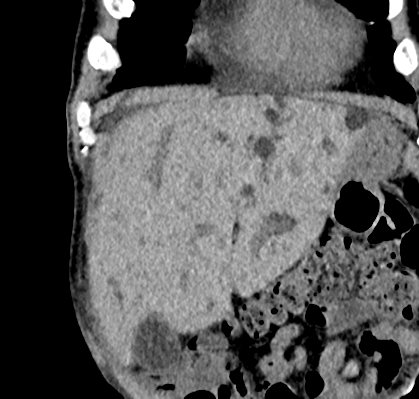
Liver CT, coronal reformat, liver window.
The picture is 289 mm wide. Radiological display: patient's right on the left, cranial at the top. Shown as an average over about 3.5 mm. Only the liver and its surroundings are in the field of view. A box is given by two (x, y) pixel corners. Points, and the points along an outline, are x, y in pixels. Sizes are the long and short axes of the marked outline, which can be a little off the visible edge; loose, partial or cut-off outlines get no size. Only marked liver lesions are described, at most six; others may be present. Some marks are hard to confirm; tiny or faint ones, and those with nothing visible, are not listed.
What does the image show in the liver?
This plane shows seven marked areas, which belong to four liver lesions. (1a) Hypoattenuating part in the left hepatic lobe, at (280, 222). (2) Round hypoattenuating focal lesion, 2.1 x 1.8 cm, in the left lobe, outline (350, 106) (361, 106) (371, 110) (372, 118) (368, 124) (354, 131) (349, 130) (345, 122) (345, 116) (347, 109). (1b) Hypoattenuating part, in the left lobe, at (274, 115). (1c) Rounded hypoattenuating part, 1.9 x 1.7 cm, in the left lobe, outline (259, 136) (273, 136) (275, 151) (272, 159) (262, 159) (253, 150) (254, 139) (258, 138). (1d) 1.0 x 0.9 cm hypoattenuating part in the left lobe, outline (245, 186) (252, 187) (252, 198) (248, 199) (242, 195) (241, 191). (3) Hypoattenuating lesion, 0.6 x 0.4 cm, in the left liver lobe, outline (218, 133) (222, 133) (225, 138) (224, 140) (218, 138). At this size, lesion 3 is too small to characterize.
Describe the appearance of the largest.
Part 1a is hypoattenuating to the liver parenchyma by about 30 HU (30 versus 60 HU).